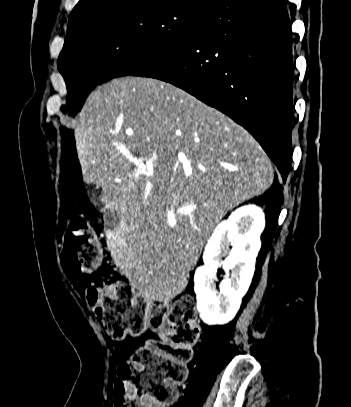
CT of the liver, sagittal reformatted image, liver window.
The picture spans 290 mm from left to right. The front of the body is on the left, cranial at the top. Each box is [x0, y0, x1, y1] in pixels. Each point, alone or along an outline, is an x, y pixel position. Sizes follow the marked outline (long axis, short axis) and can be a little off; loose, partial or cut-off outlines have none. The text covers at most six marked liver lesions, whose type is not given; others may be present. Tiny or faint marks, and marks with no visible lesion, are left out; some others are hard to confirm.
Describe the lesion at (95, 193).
Hypoattenuating focal lesion in the liver, subcapsular. It measures about 5 HU against about 75 HU in the liver around it. Its margin is well defined.
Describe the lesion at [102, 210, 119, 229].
Rounded hypoattenuating lesion in the right lobe, toward the front, subcapsular, about 17 by 15 mm. It is hypoattenuating to the liver parenchyma by about 40 HU (45 versus 85 HU).